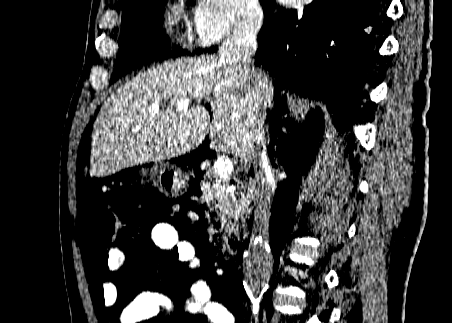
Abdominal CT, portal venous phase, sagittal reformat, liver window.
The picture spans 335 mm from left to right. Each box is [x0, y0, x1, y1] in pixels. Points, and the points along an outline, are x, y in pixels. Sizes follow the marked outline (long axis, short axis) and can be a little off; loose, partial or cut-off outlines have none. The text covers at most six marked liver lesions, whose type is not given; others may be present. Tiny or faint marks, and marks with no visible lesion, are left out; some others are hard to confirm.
This plane shows two marked areas that join into one lesion outside it. (1a) Hypoattenuating part, 9 mm, in the liver, outline 237,87 245,87 244,96 237,96 235,94 235,89. (1b) Hypoattenuating part, in the liver, at (251, 82).